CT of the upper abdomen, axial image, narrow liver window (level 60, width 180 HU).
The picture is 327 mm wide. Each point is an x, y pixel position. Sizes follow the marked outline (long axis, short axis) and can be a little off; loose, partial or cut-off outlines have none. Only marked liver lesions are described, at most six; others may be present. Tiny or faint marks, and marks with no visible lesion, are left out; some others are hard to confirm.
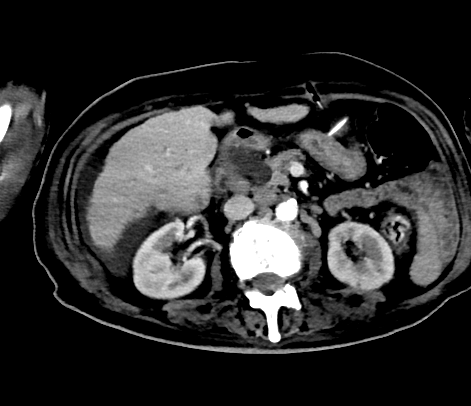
A hypoattenuating lesion is seen in the right liver lobe; it measures about 0.6 cm on this slice. It is too small to characterize. Position: (198, 200).